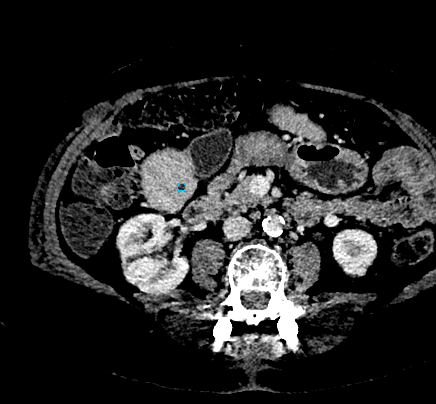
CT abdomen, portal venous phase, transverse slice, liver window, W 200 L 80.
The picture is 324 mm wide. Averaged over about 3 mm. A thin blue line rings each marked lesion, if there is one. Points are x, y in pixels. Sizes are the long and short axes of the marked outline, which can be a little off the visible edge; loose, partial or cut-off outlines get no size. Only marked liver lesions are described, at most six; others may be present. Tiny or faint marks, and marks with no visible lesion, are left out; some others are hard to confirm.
On this image: Hypoattenuating lesion in the liver, about 6 mm. It is too small to characterize.
Impression: Hypoattenuating lesion in the liver, 6 mm on this slice.